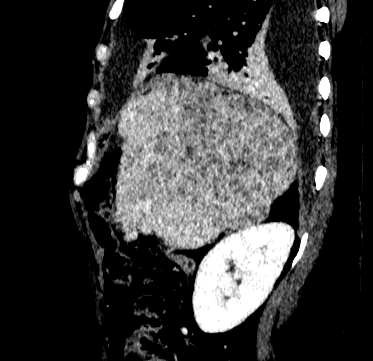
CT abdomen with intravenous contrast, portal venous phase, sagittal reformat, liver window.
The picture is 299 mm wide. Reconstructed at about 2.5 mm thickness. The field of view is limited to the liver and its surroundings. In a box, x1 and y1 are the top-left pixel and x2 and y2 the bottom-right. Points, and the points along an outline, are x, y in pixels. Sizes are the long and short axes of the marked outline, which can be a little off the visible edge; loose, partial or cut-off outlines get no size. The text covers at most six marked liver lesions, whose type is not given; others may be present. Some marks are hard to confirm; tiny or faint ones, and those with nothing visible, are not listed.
FINDINGS: This plane shows at least two marked liver lesions. (1) Large mildly hypoattenuating lesion, in the right hepatic lobe, at (251, 135). (2) Hypoattenuating focal lesion, 1.8 x 0.9 cm, in the liver, outline 162,131 167,132 167,146 166,149 163,151 156,151 155,146 158,143 158,136. Lesion 1 is hypoattenuating to the liver parenchyma by about 15 HU (95 versus 110 HU). It may consist of adjoining lesions.
IMPRESSION: Multiple liver lesions.